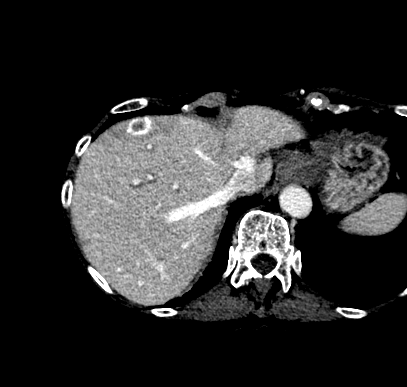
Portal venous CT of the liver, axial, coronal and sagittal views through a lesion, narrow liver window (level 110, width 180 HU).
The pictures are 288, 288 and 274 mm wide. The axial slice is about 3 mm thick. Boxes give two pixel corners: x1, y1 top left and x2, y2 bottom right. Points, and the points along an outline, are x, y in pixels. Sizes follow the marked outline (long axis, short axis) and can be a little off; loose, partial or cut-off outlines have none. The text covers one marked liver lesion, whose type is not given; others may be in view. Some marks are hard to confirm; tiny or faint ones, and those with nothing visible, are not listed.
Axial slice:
Oval hyperattenuating focal lesion in the right hepatic lobe, anteriorly, about 2.1 x 1.4 cm. Its attenuation is about 155 HU; the adjacent liver is about 125 HU. Location on the image: x1=127 y1=115 x2=153 y2=136.
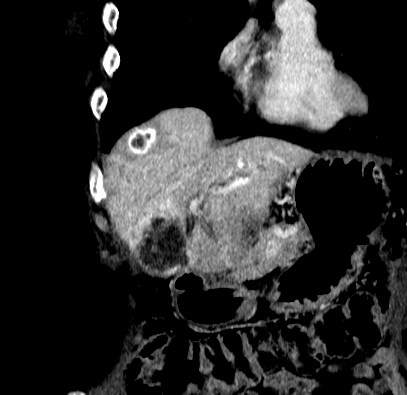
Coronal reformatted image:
2.4 x 1.9 cm. It lies within x1=127 y1=129 x2=155 y2=155.
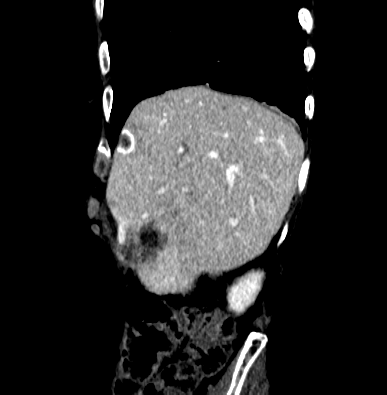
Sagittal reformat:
1.9 x 1.5 cm. It lies within x1=115 y1=129 x2=135 y2=155.
Impression: The lesion has a longest axial diameter of 21 mm over all slices, spans 19 mm from top to bottom and holds about 2.8 mL.